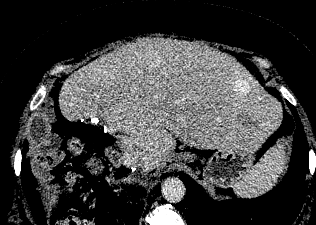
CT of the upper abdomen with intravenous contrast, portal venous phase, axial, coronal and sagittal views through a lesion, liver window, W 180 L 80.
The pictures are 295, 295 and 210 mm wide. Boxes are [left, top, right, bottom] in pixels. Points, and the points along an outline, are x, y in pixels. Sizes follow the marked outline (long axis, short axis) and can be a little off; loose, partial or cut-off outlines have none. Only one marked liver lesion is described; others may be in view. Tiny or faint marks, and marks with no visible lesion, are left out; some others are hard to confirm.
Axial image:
This slice shows a hyperattenuating lesion in the liver, about 16 x 15 mm. It measures about 135 HU against about 100 HU in the liver around it. It lies within [235, 81, 250, 95].
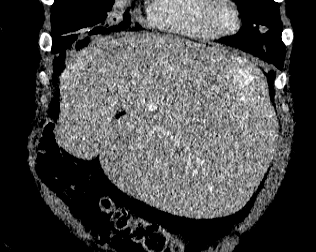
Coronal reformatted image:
Position: (241, 75).
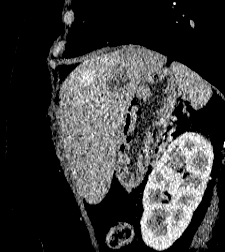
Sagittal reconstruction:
Location on the image: (88, 75).
IMPRESSION: Hyperattenuating lesion in the liver.